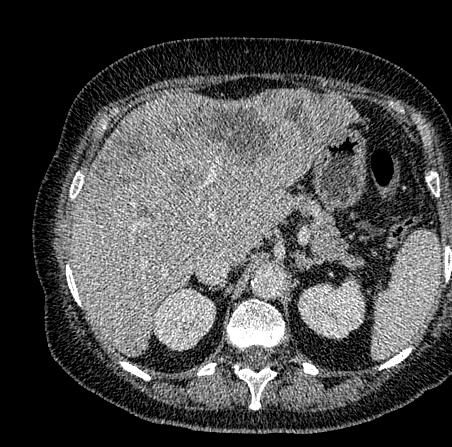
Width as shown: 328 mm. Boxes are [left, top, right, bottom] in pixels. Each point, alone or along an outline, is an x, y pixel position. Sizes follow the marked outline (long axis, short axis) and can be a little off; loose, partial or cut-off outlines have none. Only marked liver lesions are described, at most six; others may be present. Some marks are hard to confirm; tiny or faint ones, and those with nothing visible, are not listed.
Portal venous abdominal CT, transverse slice, abdominal window (level 50, width 350 HU).
There are at least four marked areas on this slice; they are parts of at least three liver lesions. (1a) Large lobulated poorly enhancing, hypoattenuating part mainly in the left lobe, abutting the liver capsule, at (246, 130). (1b) Hypoattenuating part, mostly in the right hepatic lobe, subcapsular, at (118, 164). (2) Hypoattenuating, poorly enhancing lesion, 29 by 15 mm overall, in the left liver lobe, outline 296,99 302,102 305,114 305,124 312,130 311,135 308,137 303,137 301,128 297,123 285,117 287,109. (3) 20 by 17 mm hypoattenuating lesion in the liver, within [170, 169, 194, 196]. Part 1a is hypoattenuating to the liver parenchyma by about 35 HU (50 versus 85 HU). It may consist of adjoining lesions.